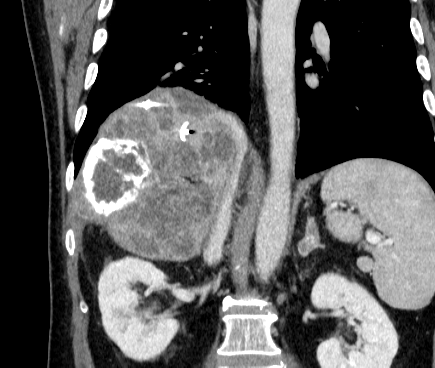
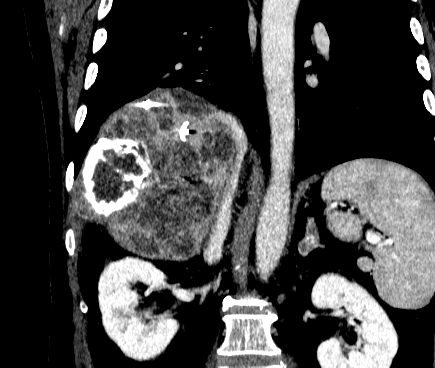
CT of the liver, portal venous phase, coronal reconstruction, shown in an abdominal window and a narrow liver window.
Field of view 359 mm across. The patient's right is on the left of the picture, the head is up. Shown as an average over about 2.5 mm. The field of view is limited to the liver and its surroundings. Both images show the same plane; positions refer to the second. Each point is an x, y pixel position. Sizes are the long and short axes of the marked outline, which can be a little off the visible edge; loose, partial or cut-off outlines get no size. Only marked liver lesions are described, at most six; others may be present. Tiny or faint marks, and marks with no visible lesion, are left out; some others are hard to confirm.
Description: Large heterogeneous lesion mainly in the right lobe, abutting the liver capsule. It could be a cluster of lesions or two adjacent lesions that have merged. A markedly hyperattenuating focus of over 500 HU lies within it. Position: (149, 167).
IMPRESSION: Large heterogeneous lesion mainly in the right lobe.